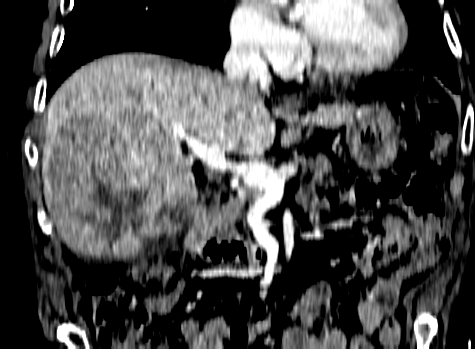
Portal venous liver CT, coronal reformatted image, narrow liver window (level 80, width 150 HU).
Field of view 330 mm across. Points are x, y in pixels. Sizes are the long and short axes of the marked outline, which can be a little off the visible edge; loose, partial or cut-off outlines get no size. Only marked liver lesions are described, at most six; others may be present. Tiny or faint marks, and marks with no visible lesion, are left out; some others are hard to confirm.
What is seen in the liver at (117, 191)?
Large hypoattenuating lesion mostly in the right hepatic lobe. It measures about 80 HU against about 105 HU in the liver around it. It enhances unevenly, from about 40 to 105 HU.
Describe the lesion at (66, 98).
Hypoattenuating lesion in the right lobe. It measures about 85 HU against about 105 HU in the liver around it.